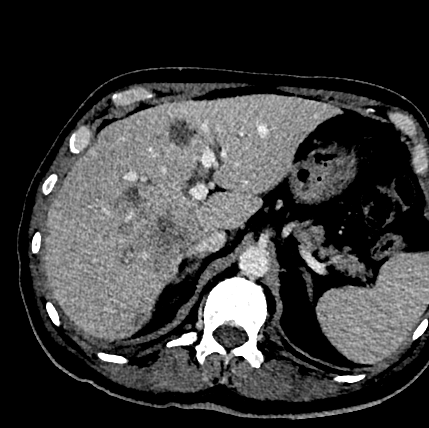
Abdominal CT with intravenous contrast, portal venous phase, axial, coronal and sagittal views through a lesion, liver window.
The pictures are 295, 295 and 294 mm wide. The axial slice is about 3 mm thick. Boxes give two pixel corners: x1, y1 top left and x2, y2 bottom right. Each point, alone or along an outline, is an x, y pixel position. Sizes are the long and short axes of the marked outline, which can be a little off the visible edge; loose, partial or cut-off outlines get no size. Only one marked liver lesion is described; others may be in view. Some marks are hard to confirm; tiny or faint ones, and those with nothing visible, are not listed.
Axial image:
Poorly enhancing, hypoattenuating focal lesion in the liver, about 20 x 20 mm. It measures about 45 HU against about 100 HU in the liver around it. It is well circumscribed. Location on the image: x1=168 y1=119 x2=196 y2=146.
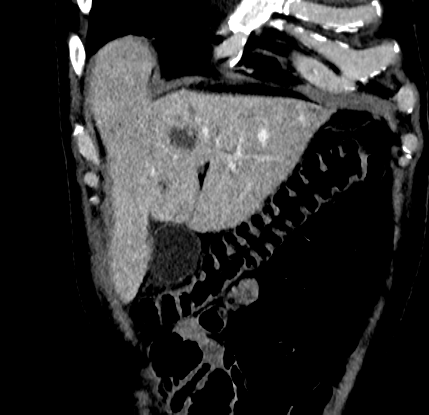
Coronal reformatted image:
22 x 18 mm. It lies within x1=168 y1=125 x2=196 y2=150.
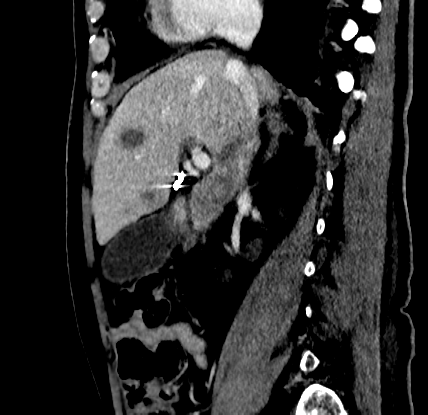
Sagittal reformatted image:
19 x 18 mm. Position: x1=119 y1=125 x2=145 y2=150.
IMPRESSION: The lesion has a longest axial diameter of 21 mm over all slices, spans 18 mm from top to bottom and holds about 3.7 mL.